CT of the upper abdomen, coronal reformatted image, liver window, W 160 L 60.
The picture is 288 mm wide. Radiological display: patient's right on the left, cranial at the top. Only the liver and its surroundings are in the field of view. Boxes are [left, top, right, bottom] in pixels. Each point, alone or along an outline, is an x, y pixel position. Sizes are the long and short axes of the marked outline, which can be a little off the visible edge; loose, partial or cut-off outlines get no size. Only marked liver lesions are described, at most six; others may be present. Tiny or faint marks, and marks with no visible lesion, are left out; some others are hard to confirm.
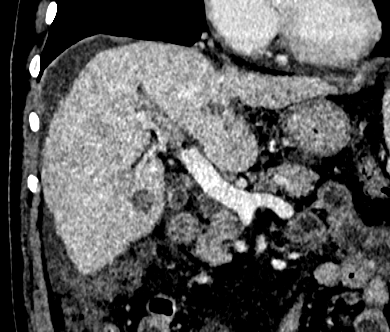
Rounded hypoattenuating focal lesion in the liver, about 19 by 18 mm. It is hypoattenuating to the liver parenchyma by about 40 HU (40 versus 80 HU). Its outline runs through 139,190 147,190 151,192 154,196 154,202 151,208 146,213 137,212 133,208 130,201 132,194.